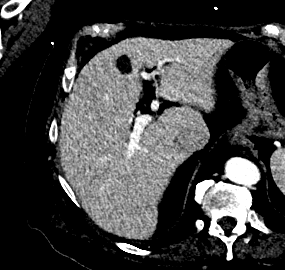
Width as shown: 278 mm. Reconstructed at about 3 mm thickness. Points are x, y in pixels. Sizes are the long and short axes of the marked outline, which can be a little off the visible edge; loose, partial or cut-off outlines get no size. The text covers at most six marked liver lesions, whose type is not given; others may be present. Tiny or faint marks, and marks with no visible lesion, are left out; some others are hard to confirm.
Abdominal CT, axial slice, liver window, W 160 L 100.
Hypoattenuating focal lesion in the right lobe, toward the front, about 1.9 x 1.5 cm. It is hypoattenuating to the liver parenchyma by about 100 HU (15 versus 115 HU). Its margin is well defined.